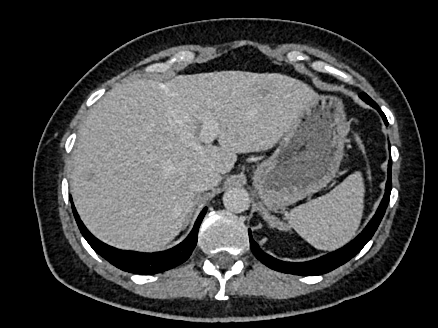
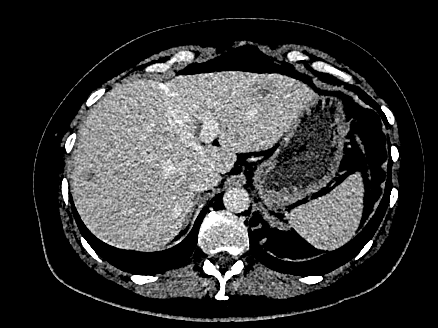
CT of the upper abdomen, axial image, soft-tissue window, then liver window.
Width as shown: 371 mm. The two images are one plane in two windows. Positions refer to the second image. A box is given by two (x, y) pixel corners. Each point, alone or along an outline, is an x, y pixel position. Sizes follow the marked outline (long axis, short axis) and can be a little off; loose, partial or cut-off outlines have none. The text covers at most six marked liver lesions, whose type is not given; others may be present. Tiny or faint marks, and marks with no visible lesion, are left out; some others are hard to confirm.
Two focal liver lesions are marked on this slice. (1) Hypoattenuating lesion, 15 x 9 mm, in the left hepatic lobe, within (258, 84)-(274, 97). (2) Hypoattenuating focal lesion, 10 x 9 mm, in the right liver lobe, within (83, 170)-(94, 180). Lesion 1 is hypoattenuating to the liver parenchyma by about 25 HU (60 versus 85 HU).